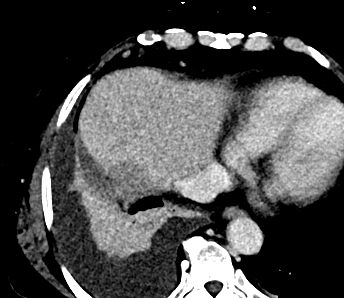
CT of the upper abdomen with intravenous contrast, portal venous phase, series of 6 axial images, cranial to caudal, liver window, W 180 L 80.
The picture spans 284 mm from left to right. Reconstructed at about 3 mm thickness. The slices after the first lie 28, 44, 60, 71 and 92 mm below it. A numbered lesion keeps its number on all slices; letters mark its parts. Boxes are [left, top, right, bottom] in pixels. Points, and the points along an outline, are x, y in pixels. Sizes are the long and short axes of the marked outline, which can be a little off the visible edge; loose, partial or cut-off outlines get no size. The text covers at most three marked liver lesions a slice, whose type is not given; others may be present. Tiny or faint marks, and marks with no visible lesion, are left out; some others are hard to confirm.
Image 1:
(1) Hypoattenuating lesion mainly in the right lobe. This slice passes near its upper end. Its attenuation is about 70 HU; the adjacent liver is about 100 HU. It lies at (125, 182).
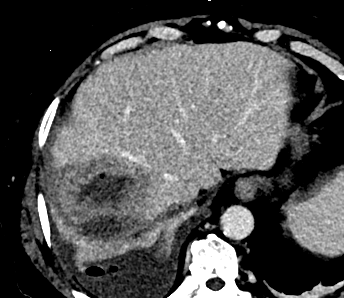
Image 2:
(1) Hypoattenuating lesion in the right hepatic lobe, about 89 by 73 mm. It measures about 60 HU against about 95 HU in the liver around it. It is partially enhancing, ranging from about 20 to 85 HU. It lies within [48, 155, 152, 240].
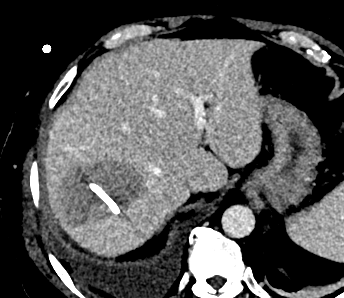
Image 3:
(1) A heterogeneous lesion is seen in the right lobe; it measures about 75 by 47 mm on this slice. It contains markedly hyperattenuating material (over 1000 HU) at (95, 188). Position: [57, 159, 145, 226].
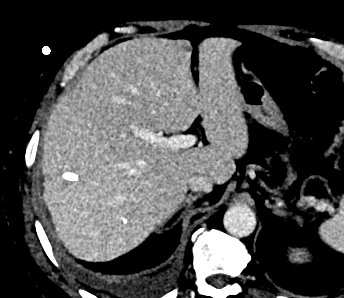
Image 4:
(2) This slice shows a hypoattenuating focal lesion in the left liver lobe, subcapsular, about 6 mm. It lies within [184, 45, 190, 50].
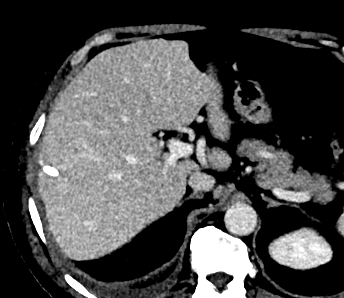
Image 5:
No marked lesion here.
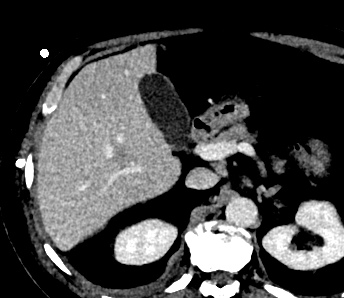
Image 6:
(3) This slice shows a round hypoattenuating focal lesion in the right hepatic lobe. It is larger on the slices below. Its attenuation is about 80 HU; the adjacent liver is about 105 HU. Location on the image: (121, 156).
Conclusion: Three marked liver lesions are seen on these slices in both lobes.